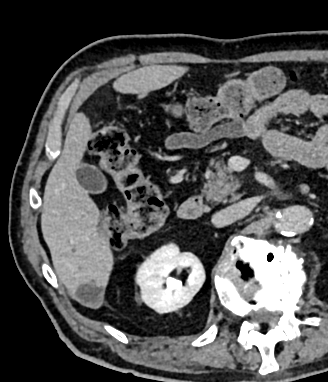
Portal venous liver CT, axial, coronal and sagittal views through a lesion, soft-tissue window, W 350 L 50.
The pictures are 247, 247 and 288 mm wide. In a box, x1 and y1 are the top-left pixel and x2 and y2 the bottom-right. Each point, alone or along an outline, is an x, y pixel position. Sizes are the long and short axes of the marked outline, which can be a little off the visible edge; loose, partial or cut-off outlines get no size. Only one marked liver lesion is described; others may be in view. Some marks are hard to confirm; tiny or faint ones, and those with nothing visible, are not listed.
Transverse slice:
There is a hypoattenuating lesion in the right lobe, toward the back, subcapsular, measuring about 21 x 17 mm. It is hypoattenuating to the liver parenchyma by about 80 HU (20 versus 100 HU). Outline: 91,282 94,282 102,288 102,296 100,300 94,304 84,303 80,301 76,296 76,291 79,286.
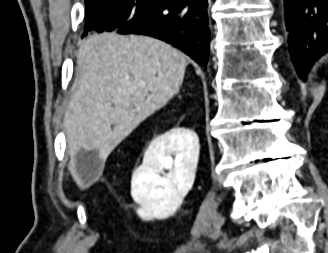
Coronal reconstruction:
27 x 23 mm. Outline: 80,149 98,150 99,157 102,160 102,167 99,174 88,182 83,182 76,170 75,155.
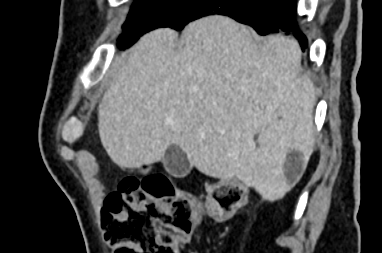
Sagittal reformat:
26 x 16 mm. Its edge follows 290,149 298,150 303,155 303,169 293,182 287,181 285,178 283,167 287,151.
IMPRESSION: The lesion spans 21 mm transverse, 17 mm anteroposterior and 26 mm craniocaudal, volume about 4.6 mL.